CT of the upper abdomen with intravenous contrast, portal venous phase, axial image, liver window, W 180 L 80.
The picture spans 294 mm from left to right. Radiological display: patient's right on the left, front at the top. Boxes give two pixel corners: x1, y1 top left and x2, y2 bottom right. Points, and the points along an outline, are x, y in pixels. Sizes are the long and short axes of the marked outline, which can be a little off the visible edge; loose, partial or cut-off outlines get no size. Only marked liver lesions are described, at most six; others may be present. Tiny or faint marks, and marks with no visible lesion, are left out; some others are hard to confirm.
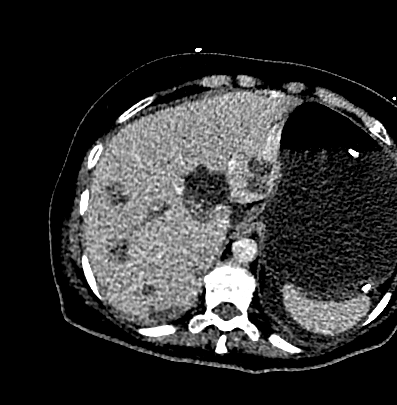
FINDINGS: Six focal liver lesions are marked on this slice. (1) Hypoattenuating mass, 42 by 34 mm, in the liver, within x1=183 y1=166 x2=228 y2=222. (2) 29 by 21 mm ovoid hypoattenuating lesion mainly in the left lobe, within x1=245 y1=157 x2=272 y2=194. (3) Hypoattenuating, poorly enhancing lesion, 19 by 16 mm, in the right lobe, within x1=106 y1=182 x2=129 y2=205. (4) 18 by 14 mm hypoattenuating, poorly enhancing focal lesion in the right lobe, within x1=110 y1=240 x2=129 y2=262. (5) Poorly enhancing, hypoattenuating focal lesion in the right hepatic lobe, toward the back, at (157, 313). (6) 10 by 8 mm round hypoattenuating, poorly enhancing lesion in the right hepatic lobe, toward the back, within x1=142 y1=285 x2=153 y2=295. Lesion 1 is hypoattenuating to the liver parenchyma by about 70 HU (25 versus 95 HU). It enhances only in part, measuring from about 0 to 75 HU. Its margin is well defined.
Summary: Six liver lesions in both lobes, the largest 4.2 cm on this slice. All are hypoattenuating to the liver.